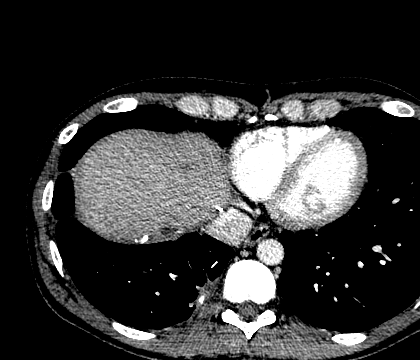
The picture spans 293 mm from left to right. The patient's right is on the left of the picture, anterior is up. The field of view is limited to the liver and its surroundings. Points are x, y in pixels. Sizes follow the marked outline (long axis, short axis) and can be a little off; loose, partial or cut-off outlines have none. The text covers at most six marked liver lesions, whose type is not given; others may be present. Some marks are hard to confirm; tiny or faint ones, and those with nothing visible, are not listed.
Liver CT, axial slice, narrow liver window (level 70, width 200 HU).
On this image: This slice shows two marked liver lesions. (1) Oval hypoattenuating lesion in the right lobe, posteriorly, at (168, 231). It is larger on the slices below. (2) Hypoattenuating lesion, in the liver, at (185, 167). It is larger on the slices below. Lesion 1 is hypoattenuating to the liver parenchyma by about 55 HU (20 versus 75 HU).
Summary: Two liver lesions on this slice.